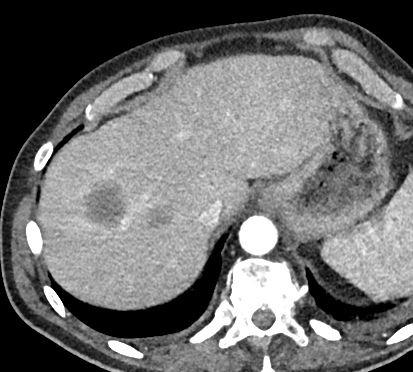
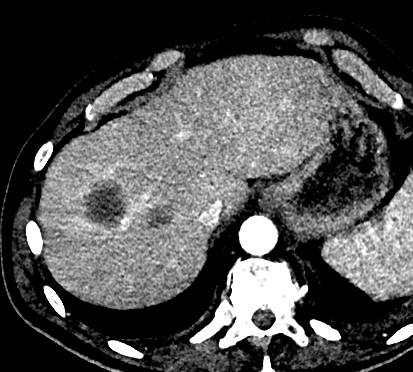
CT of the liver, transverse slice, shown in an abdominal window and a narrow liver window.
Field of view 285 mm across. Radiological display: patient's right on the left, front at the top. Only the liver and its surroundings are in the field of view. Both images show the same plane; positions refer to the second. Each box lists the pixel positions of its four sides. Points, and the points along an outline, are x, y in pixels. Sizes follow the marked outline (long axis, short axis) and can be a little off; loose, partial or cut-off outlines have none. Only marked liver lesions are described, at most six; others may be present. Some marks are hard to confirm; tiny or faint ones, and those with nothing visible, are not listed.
Two focal liver lesions are marked on this slice. (1) Round hypoattenuating mass, 3.1 x 2.8 cm, in the right hepatic lobe, within left=85, top=183, right=125, bottom=225. (2) Hypoattenuating lesion, 1.8 x 1.4 cm, in the right hepatic lobe, within left=148, top=207, right=172, bottom=227. Lesion 1's attenuation is about 50 HU; the adjacent liver is about 120 HU.